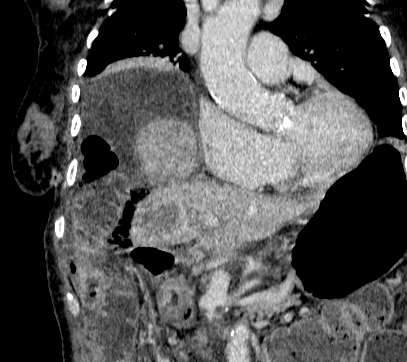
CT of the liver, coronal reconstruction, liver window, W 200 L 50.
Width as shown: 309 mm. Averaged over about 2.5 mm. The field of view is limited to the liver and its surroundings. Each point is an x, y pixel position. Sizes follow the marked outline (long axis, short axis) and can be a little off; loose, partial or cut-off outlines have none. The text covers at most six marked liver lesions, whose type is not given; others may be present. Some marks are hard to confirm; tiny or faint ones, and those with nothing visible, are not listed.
On this image: This plane shows an ovoid hypoattenuating lesion in the right liver lobe, about 32 by 22 mm. It is hypoattenuating to the liver parenchyma by about 25 HU (45 versus 70 HU).
Conclusion: Ovoid hypoattenuating lesion in the right liver lobe, 3.2 cm on this plane.